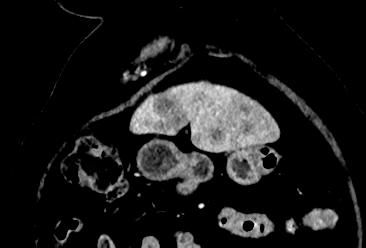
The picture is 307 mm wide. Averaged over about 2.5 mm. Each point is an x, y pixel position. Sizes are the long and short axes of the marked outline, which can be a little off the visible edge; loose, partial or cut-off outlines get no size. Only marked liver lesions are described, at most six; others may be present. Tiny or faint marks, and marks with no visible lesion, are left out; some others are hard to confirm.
CT abdomen with intravenous contrast, portal venous phase, coronal reformat, liver window.
FINDINGS: This plane shows three marked areas, which belong to two liver lesions. (1a) Mildly hypoattenuating part, in the left hepatic lobe, subcapsular, at (244, 116). (2) 33 x 29 mm rounded hypoattenuating mass lesion in the left lobe, subcapsular, at (171, 116). (1b) Mildly hypoattenuating part, 14 x 10 mm, in the left liver lobe, at (200, 95). Part 1a is hypoattenuating to the liver parenchyma by about 10 HU (90 versus 100 HU). It may consist of adjoining lesions.
IMPRESSION: Multiple liver lesions in the left lobe. All are hypoattenuating to the liver.